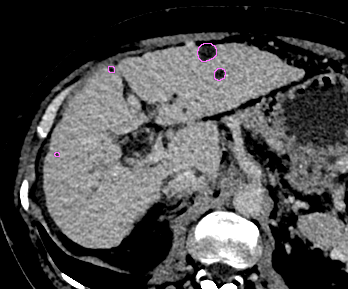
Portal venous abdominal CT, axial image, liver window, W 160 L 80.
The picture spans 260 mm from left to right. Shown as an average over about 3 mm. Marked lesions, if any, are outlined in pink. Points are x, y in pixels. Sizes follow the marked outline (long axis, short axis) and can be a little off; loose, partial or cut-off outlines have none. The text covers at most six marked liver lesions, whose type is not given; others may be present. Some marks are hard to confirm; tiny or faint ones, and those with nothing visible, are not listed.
{"findings": "Four marked liver lesions are seen on this slice. (1) Rounded hypoattenuating lesion, 1.4 x 1.2 cm, in the left hepatic lobe, abutting the liver capsule, at (207, 51). (2) 0.8 cm hypoattenuating lesion in the left hepatic lobe, at (219, 74). (3) Hypoattenuating lesion, 0.4 cm, in the liver, at (111, 69). (4) 0.3 cm hypoattenuating lesion in the right liver lobe, at (56, 154). At this size, lesions 2, 3 and 4 are too small to characterize.", "appearance": "Lesion 1 is hypoattenuating to the liver parenchyma by about 75 HU (20 versus 95 HU). Its margin is well defined.", "impression": "Four liver lesions in both lobes, the largest 1.4 cm on this slice. All are hypoattenuating to the liver."}